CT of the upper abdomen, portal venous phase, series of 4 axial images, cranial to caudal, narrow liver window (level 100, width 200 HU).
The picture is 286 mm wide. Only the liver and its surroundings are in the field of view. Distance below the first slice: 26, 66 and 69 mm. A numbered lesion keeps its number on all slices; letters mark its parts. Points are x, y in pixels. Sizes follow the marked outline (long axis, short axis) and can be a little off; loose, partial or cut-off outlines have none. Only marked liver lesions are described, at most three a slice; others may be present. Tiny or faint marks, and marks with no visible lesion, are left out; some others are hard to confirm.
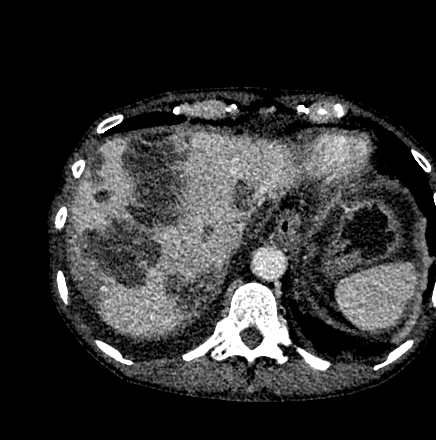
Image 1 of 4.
There are six marked areas on this slice; they are parts of four liver lesions. (1a) Hypoattenuating part mainly in the right lobe, 106 x 53 mm overall, at (126, 249). (1b) 34 x 27 mm hypoattenuating part in the liver, at (191, 294). (2) Hypoattenuating lesion, 21 x 17 mm, in the liver, at (243, 193). Part 1a measures about 55 HU against about 115 HU in the liver around it. It enhances only in part, measuring from about 25 to 95 HU.
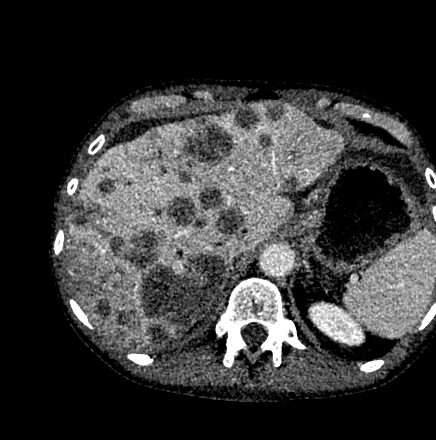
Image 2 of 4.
This slice shows at least nine marked areas, which belong to at least three liver lesions. (1a) Large hypoattenuating part, mainly in the right lobe, at (172, 301). (1b) Lobulated hypoattenuating part in the liver, 52 x 28 mm overall, at (184, 212). (1c) Lobulated hypoattenuating part in the liver, at (207, 143). Part 1a's attenuation is about 55 HU; the adjacent liver is about 110 HU. It is partially enhancing, ranging from about 30 to 105 HU.
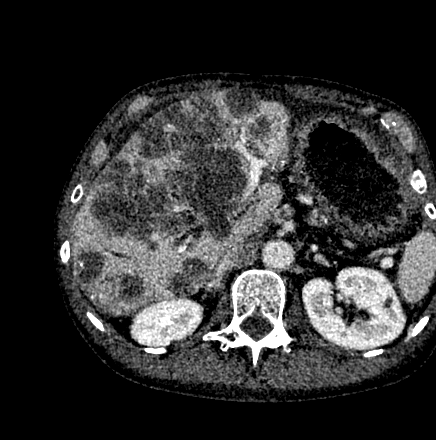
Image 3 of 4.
There are five marked areas on this slice; they are parts of two liver lesions. (1a) Lobulated hypoattenuating part in the liver, 112 x 86 mm overall, at (209, 182). (1b) Hypoattenuating, poorly enhancing part, 41 x 22 mm overall, in the left lobe, at (238, 105). (1c) Oval hypoattenuating part, 31 x 20 mm, mostly in the right hepatic lobe, at (195, 273). Part 1a's attenuation is about 55 HU; the adjacent liver is about 110 HU. It is partially enhancing, ranging from about 30 to 95 HU.
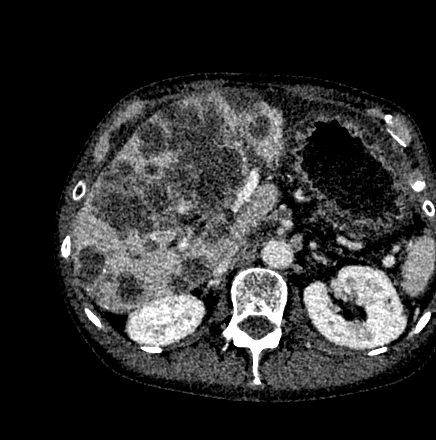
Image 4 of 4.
This slice shows six marked areas, which belong to two liver lesions. (1a) Hypoattenuating part, 109 x 91 mm overall, in the liver, at (207, 177). (1b) Lobulated hypoattenuating, poorly enhancing part, 42 x 20 mm overall, in the left lobe, at (240, 102). (1c) 31 x 20 mm oval hypoattenuating, poorly enhancing part mainly in the right lobe, at (195, 271). Part 1a is hypoattenuating to the liver parenchyma by about 55 HU (55 versus 110 HU). It enhances only in part, measuring from about 30 to 100 HU.
Summary: Marked liver lesions in both lobes, with areas that join one another between slices.